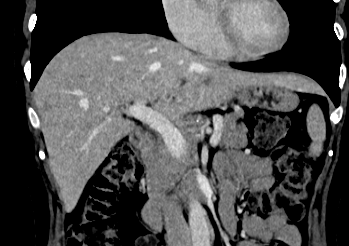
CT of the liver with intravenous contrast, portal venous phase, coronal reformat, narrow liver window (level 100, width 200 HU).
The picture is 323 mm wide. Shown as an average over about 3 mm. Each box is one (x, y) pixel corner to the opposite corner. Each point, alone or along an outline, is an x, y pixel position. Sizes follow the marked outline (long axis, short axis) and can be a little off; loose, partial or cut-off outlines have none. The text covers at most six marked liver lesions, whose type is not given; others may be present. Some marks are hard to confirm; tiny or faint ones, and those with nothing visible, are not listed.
Findings: There is a hypoattenuating focal lesion in the liver. Its attenuation is about 75 HU; the adjacent liver is about 110 HU. Position: (208, 80).
Summary: Hypoattenuating focal lesion in the liver.